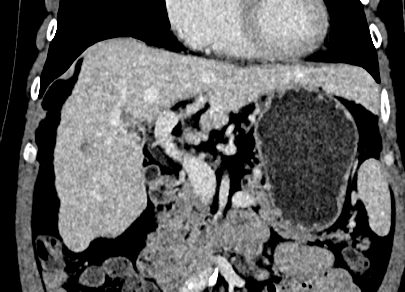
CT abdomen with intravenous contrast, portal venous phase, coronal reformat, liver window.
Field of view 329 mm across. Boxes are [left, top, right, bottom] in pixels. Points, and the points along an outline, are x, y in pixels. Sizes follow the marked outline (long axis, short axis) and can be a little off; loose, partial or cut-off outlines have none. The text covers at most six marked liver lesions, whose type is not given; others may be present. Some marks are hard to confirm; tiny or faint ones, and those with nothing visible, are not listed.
Round hypoattenuating lesion in the right lobe, about 10 by 9 mm. It is hypoattenuating to the liver parenchyma by about 35 HU (65 versus 100 HU). Its bounding box is [79, 142, 90, 152].